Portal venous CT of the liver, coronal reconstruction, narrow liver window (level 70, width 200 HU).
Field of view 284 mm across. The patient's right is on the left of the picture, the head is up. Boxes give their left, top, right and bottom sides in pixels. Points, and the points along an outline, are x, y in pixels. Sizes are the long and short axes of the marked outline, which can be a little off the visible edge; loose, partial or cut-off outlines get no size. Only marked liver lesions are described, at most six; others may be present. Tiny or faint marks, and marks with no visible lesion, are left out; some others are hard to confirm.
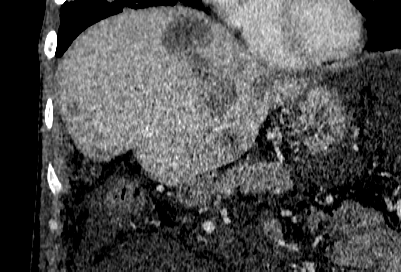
- Findings: This plane shows at least four marked areas, which belong to at least two liver lesions. (1a) Hypoattenuating, poorly enhancing part in the liver, 7.8 x 3.5 cm overall, outline (181, 13) (192, 13) (204, 18) (211, 33) (211, 41) (204, 51) (204, 56) (216, 74) (229, 79) (236, 86) (237, 97) (222, 114) (211, 116) (205, 111) (203, 102) (205, 88) (198, 81) (188, 59) (169, 53) (162, 43) (163, 31) (173, 17). (1b) 2.1 x 1.9 cm hypoattenuating part in the left liver lobe, within left=215, top=129, right=242, bottom=155. (1c) 2.2 x 1.5 cm ovoid hypoattenuating part in the left liver lobe, within left=249, top=74, right=272, bottom=101. (2) Hypoattenuating lesion, in the right liver lobe, at (71, 108). This plane passes near its edge.
- Appearance: Part 1a is hypoattenuating to the liver parenchyma by about 35 HU (45 versus 80 HU). It may consist of adjoining lesions.
- Impression: Multiple liver lesions in both lobes, up to 7.8 cm here. All are hypoattenuating to the liver.